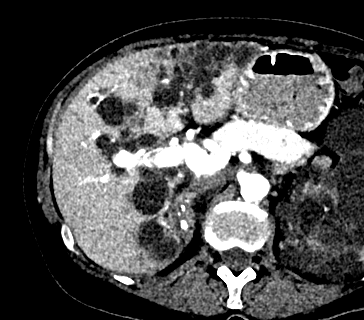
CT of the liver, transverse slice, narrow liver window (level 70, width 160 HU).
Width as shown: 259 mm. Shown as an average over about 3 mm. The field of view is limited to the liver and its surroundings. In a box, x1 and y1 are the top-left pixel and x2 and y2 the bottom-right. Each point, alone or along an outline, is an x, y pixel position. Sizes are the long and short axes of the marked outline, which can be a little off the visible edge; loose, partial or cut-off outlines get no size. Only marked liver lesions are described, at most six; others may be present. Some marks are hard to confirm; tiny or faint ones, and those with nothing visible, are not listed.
Description: There are five marked areas on this slice; they are parts of two liver lesions. (1) Large lobulated hypoattenuating mass lesion, mainly in the left lobe, abutting the liver capsule, at (181, 79). (2a) Hypoattenuating part in the right lobe, at (123, 115). (2b) 3.2 x 2.6 cm hypoattenuating part in the right liver lobe, outline 153,172 160,172 166,175 169,180 169,195 162,209 158,213 154,215 146,215 135,208 129,200 129,195 143,176. (2c) Oval hypoattenuating part, 3.4 x 2.4 cm, in the right lobe, posteriorly, subcapsular, outline 152,219 158,221 170,229 179,243 179,251 177,255 168,262 162,262 152,258 139,245 137,238 138,231 145,222. (2d) Hypoattenuating part, in the right lobe, at (144, 143). Lesion 1 measures about 30 HU against about 95 HU in the liver around it. Its attenuation is heterogeneous, from about 5 to 80 HU. It could be a cluster of lesions or two adjacent lesions that have merged.
Impression: Multiple liver lesions in both lobes. All are hypoattenuating to the liver.